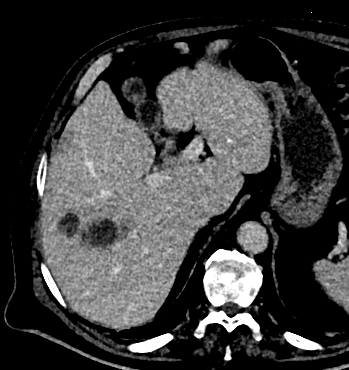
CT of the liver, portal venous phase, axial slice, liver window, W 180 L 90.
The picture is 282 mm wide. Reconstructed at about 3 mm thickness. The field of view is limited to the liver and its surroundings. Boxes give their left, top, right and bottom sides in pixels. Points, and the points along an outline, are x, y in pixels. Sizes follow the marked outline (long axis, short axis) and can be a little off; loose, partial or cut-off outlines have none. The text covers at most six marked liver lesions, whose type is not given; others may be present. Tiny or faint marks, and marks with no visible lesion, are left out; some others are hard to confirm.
Lobulated hypoattenuating mass in the right liver lobe. It is larger on the slices below. Its attenuation is about 40 HU; the adjacent liver is about 95 HU. It is partially enhancing, ranging from about 20 to 75 HU. It could be a cluster of lesions or two adjacent lesions that have merged. Position: (100, 233).